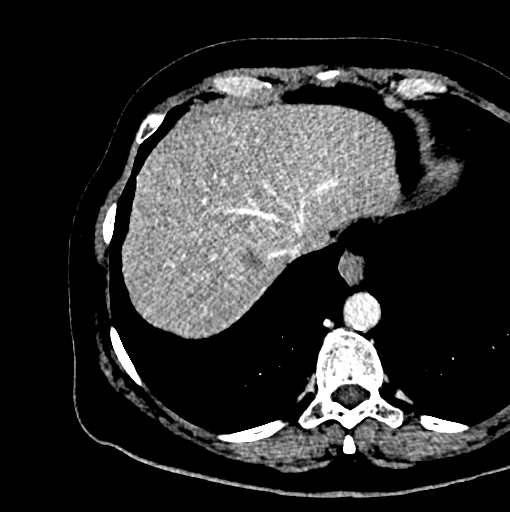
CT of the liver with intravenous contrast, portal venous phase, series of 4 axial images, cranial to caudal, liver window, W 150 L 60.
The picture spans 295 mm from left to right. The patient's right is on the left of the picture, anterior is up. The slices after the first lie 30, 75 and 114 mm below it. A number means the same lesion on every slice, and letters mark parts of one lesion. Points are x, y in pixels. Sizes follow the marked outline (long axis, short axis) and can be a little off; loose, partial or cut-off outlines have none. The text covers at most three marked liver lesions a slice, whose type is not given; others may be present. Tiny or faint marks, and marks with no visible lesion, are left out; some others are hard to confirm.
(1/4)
(1) This slice shows a hypoattenuating lesion in the liver, about 14 by 10 mm. Its attenuation is about 55 HU; the adjacent liver is about 80 HU. Location on the image: (250, 259).
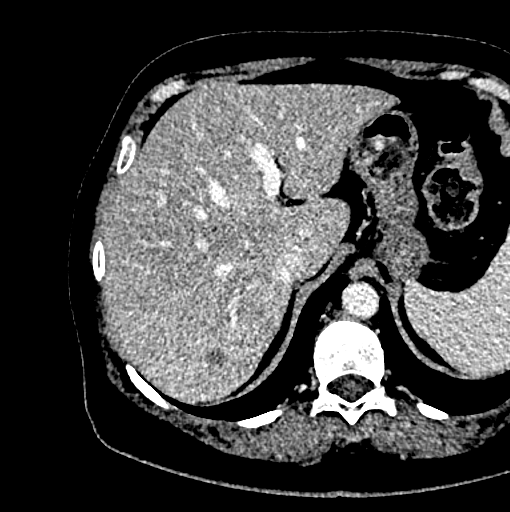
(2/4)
(2) A rounded poorly enhancing, hypoattenuating focal lesion is seen in the right hepatic lobe; it measures about 12 by 10 mm on this slice. It is hypoattenuating to the liver parenchyma by about 40 HU (45 versus 85 HU). Position: (216, 358).
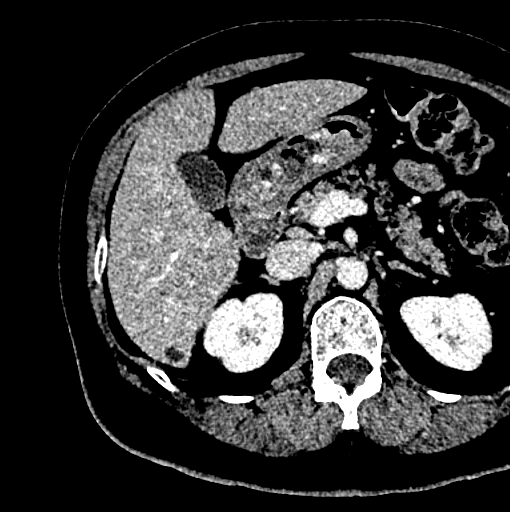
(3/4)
This slice shows two marked liver lesions. (3) Hypoattenuating lesion, 12 by 9 mm, in the right lobe, subcapsular, at (173, 355). (4) 3 mm hypoattenuating lesion in the right hepatic lobe, at (209, 257). Lesion 4 is too small to characterize. Lesion 3 is hypoattenuating to the liver parenchyma by about 70 HU (10 versus 80 HU).
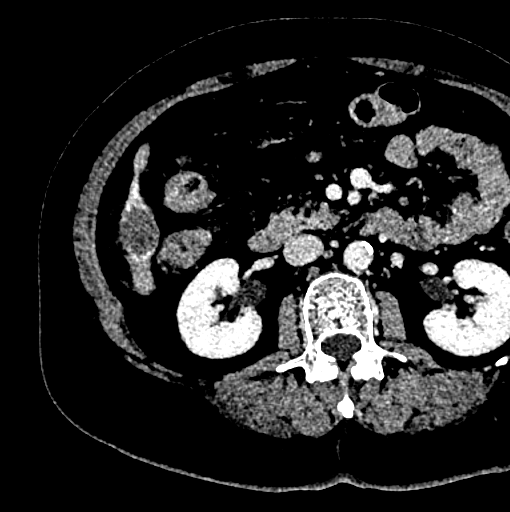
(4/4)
(5) There is a round focal lesion in the right lobe, measuring about 25 by 22 mm.
IMPRESSION: Five marked liver lesions are seen on these slices. The largest has a longest axial diameter of 26 mm over all slices, spans 24 mm from top to bottom and holds about 6.9 mL.